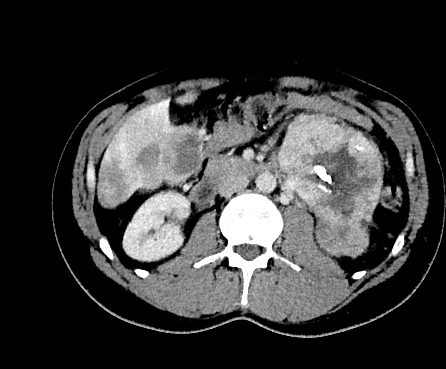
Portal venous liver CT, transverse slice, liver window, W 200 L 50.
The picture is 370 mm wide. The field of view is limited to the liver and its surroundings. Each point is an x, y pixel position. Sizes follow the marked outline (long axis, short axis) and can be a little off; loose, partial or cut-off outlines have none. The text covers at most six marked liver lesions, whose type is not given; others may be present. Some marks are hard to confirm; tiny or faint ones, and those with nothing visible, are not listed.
- Findings: Two marked liver lesions are seen on this slice. (1) Lobulated hypoattenuating mass, mainly in the right lobe, at (177, 156). (2) Oval mass lesion, 31 x 19 mm, in the right liver lobe, at (112, 178).
- Appearance: Lesion 1 measures about 65 HU against about 90 HU in the liver around it. It could be a cluster of lesions or two adjacent lesions that have merged.
- Impression: Two liver lesions in the right lobe on this slice.